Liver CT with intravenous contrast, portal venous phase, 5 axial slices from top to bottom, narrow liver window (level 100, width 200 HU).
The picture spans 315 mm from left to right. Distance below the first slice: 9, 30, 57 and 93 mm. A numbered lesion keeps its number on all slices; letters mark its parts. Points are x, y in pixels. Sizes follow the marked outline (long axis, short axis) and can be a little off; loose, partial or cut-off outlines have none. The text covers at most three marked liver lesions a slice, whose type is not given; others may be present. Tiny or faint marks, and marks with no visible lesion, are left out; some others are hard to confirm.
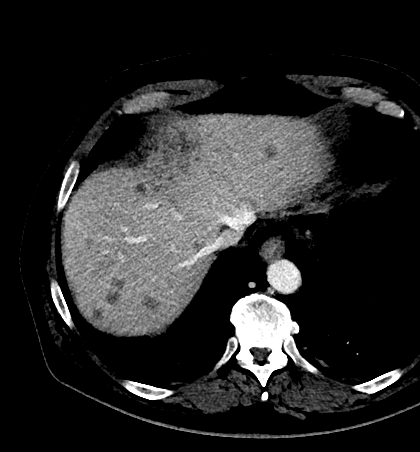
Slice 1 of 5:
This slice shows seven marked areas, which belong to six liver lesions. (1) Hypoattenuating mass lesion in the liver, at (174, 147). (2a) 1.1 x 0.9 cm hypoattenuating part in the right liver lobe, posteriorly, at (112, 297). (3) 1.0 x 0.9 cm hypoattenuating lesion in the left hepatic lobe, at (270, 152). Lesion 1 is hypoattenuating to the liver parenchyma by about 30 HU (75 versus 105 HU).
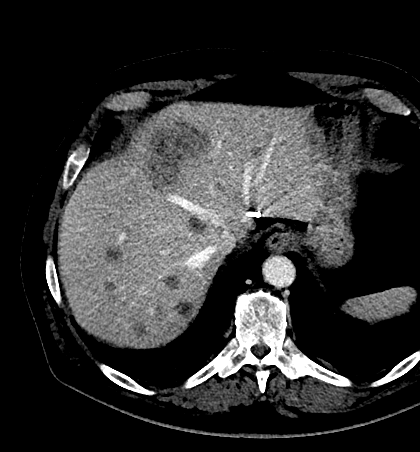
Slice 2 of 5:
Seven focal liver lesions are marked on this slice. (1) Hypoattenuating mass lesion, in the liver, at (171, 145). (4) Hypoattenuating lesion, 1.5 x 1.2 cm, in the liver, at (197, 225). (5) 1.3 x 1.2 cm round poorly enhancing, hypoattenuating lesion in the right hepatic lobe, toward the back, at (184, 308). Lesion 1 is hypoattenuating to the liver parenchyma by about 35 HU (75 versus 110 HU).
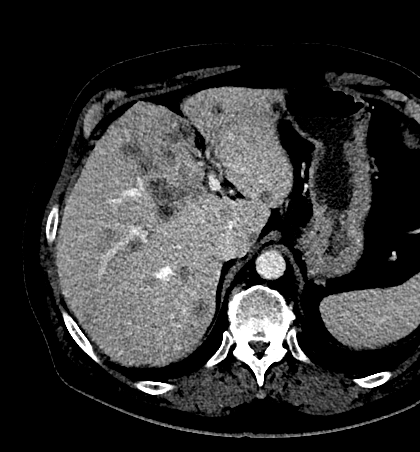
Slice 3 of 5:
At least eight marked liver lesions are seen on this slice. (1) Large hypoattenuating mass lesion in the liver, at (171, 187). (6) 1.1 x 1.0 cm rounded hypoattenuating lesion in the right liver lobe, toward the back, at (200, 309). (7) 1.1 x 0.9 cm hypoattenuating lesion in the right liver lobe, at (134, 245). Lesion 1 measures about 85 HU against about 110 HU in the liver around it. It shows heterogeneous contrast enhancement, from about 50 to 110 HU.
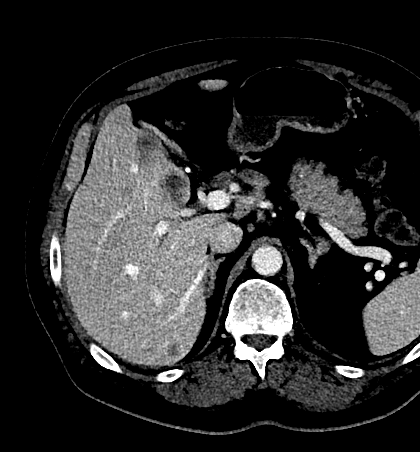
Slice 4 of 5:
There are three marked areas on this slice; they are parts of two liver lesions. (1a) Hypoattenuating part, in the liver, at (174, 185). It is larger on the slices above. (1b) Hypoattenuating part in the liver, at (147, 145). It is larger on the slices above. (8) Round hypoattenuating lesion, 1.0 x 0.9 cm, in the right hepatic lobe, posteriorly, at (174, 351). Part 1a is hypoattenuating to the liver parenchyma by about 55 HU (65 versus 120 HU). It is partially enhancing, ranging from about 30 to 100 HU.
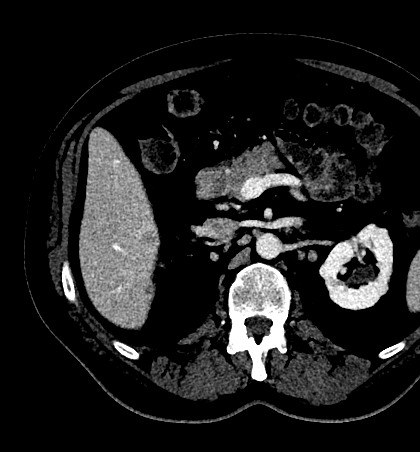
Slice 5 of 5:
(9) This slice shows a hypoattenuating lesion in the right lobe. Location on the image: (149, 238).
Conclusion: More than 15 liver lesions are marked in the scan in both lobes.